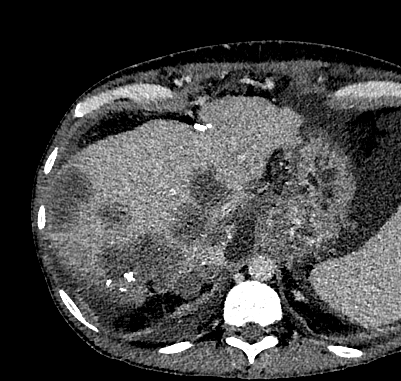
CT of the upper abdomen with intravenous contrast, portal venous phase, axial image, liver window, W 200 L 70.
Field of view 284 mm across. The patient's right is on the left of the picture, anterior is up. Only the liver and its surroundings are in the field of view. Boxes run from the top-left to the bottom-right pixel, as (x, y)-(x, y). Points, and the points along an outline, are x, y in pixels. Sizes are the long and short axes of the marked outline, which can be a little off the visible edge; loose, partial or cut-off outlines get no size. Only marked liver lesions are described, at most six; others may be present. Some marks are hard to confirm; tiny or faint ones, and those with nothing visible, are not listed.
Description: There are at least four marked areas on this slice; they are parts of at least three liver lesions. (1a) Hypoattenuating part mostly in the right hepatic lobe, 109 by 40 mm overall, outline (210, 167) (218, 170) (230, 195) (223, 204) (209, 211) (209, 233) (181, 247) (182, 260) (176, 274) (165, 282) (133, 274) (128, 274) (121, 283) (113, 281) (99, 264) (101, 251) (146, 236) (170, 240) (169, 223) (173, 212) (182, 204) (193, 201) (190, 190) (192, 176). (2) Ovoid poorly enhancing, hypoattenuating lesion, 48 by 32 mm, in the right liver lobe, outline (67, 167) (75, 167) (88, 177) (93, 187) (94, 195) (89, 202) (80, 208) (77, 221) (74, 225) (64, 231) (55, 232) (50, 229) (47, 218) (48, 190) (56, 175). (1b) 23 by 19 mm hypoattenuating, poorly enhancing part in the right liver lobe, outline (106, 203) (118, 203) (123, 206) (128, 213) (129, 220) (123, 225) (107, 228) (102, 223) (98, 215) (100, 206). (3) Hypoattenuating lesion, in the liver, at (216, 238). Part 1a is hypoattenuating to the liver parenchyma by about 35 HU (40 versus 75 HU). Its outline is notched, as when neighboring lesions touch. A markedly hyperattenuating focus of over 1000 HU lies within it at (130, 273).
Conclusion: Multiple liver lesions, up to 10.9 cm here. All are hypoattenuating to the liver.